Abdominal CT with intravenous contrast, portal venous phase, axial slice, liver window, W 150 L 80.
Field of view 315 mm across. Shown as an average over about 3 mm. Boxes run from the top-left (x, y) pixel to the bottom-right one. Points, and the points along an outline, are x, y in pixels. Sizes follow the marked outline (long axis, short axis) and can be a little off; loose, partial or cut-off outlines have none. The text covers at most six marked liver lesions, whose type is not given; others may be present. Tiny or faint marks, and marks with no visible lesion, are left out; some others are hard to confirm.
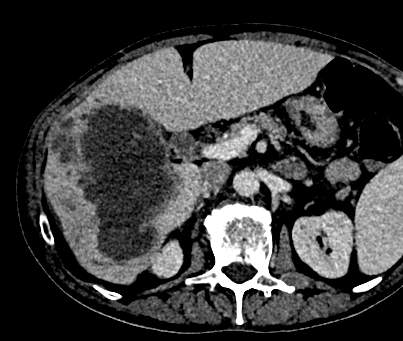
On this image: One marked liver lesion appears as two separate parts on this slice. (1a) Lobulated poorly enhancing, hypoattenuating part, 128 by 77 mm overall, mostly in the right hepatic lobe, within (51, 104) to (179, 264). (1b) Hypoattenuating part in the right hepatic lobe, at (70, 206). Part 1a's attenuation is about 35 HU; the adjacent liver is about 85 HU. Its outline is notched, as when neighboring lesions touch.